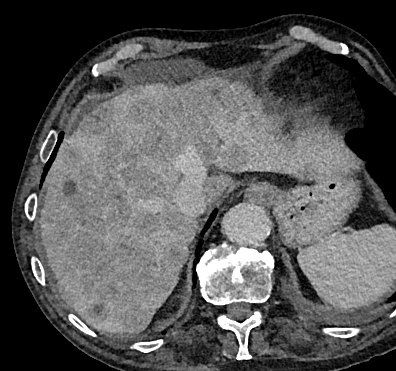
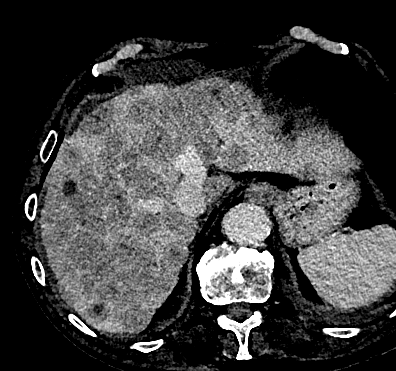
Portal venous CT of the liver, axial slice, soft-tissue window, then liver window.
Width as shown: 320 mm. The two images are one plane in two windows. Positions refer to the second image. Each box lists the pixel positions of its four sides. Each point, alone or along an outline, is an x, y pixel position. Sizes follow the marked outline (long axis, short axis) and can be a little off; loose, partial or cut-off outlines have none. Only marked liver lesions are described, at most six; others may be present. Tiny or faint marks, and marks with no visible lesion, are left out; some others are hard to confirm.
One marked liver lesion appears as at least seven separate parts on this slice. (1a) Large faintly hypoattenuating part, mainly in the right lobe, at (116, 272). (1b) Hypoattenuating part, 42 by 22 mm, mainly in the left lobe, within left=197, top=133, right=246, bottom=169. (1c) Ovoid hypoattenuating part, 30 by 22 mm, in the right lobe, anteriorly, within left=81, top=102, right=113, bottom=133. (1d) Hypoattenuating part in the liver, at (214, 186). (1e) Hypoattenuating part, 15 by 12 mm, in the right liver lobe, within left=63, top=148, right=79, bottom=165. (1f) Hypoattenuating part, 12 by 9 mm, in the left lobe, within left=249, top=114, right=260, bottom=127. Part 1a is hypoattenuating to the liver parenchyma by about 15 HU (70 versus 85 HU). It may consist of adjoining lesions.